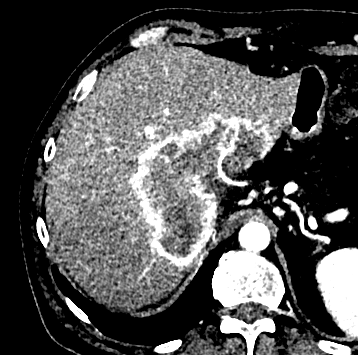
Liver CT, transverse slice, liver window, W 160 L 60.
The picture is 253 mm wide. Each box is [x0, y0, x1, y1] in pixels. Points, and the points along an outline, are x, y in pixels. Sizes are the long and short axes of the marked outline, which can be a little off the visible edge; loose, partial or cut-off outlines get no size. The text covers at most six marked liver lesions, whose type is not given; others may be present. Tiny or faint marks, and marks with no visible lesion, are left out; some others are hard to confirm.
Description: A large lesion is seen in the liver. It is heterogeneous, ranging from about 25 to 120 HU. It may consist of adjoining lesions. Location on the image: (216, 156).
IMPRESSION: Large lesion in the liver.